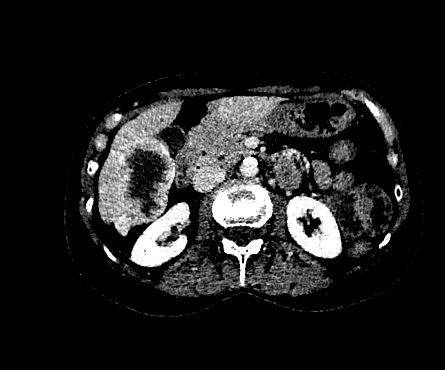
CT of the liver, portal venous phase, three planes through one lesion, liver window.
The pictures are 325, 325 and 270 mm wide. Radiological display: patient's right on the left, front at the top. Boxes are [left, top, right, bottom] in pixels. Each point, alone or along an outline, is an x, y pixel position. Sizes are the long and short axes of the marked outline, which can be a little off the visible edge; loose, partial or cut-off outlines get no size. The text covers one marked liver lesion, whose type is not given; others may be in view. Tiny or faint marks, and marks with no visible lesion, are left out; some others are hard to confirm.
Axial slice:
Ovoid hypoattenuating lesion in the right liver lobe, about 5.4 x 3.6 cm. It measures about 50 HU against about 120 HU in the liver around it. It enhances only in part. Outline: 141,143 157,143 160,145 168,154 171,169 173,172 173,178 167,189 166,201 163,207 156,214 150,216 139,214 127,207 123,203 120,195 121,183 127,168 126,159 128,155.
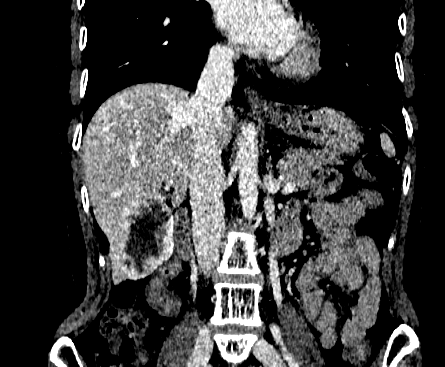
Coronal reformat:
6.0 x 3.9 cm overall. Outline: 149,201 171,209 168,218 173,224 168,229 172,240 168,244 172,250 145,278 129,278 128,267 120,260 128,239 122,219 130,205.
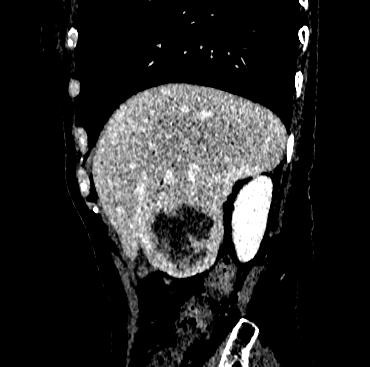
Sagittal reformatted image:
Location on the image: (179, 237).
Summary: Ovoid hypoattenuating lesion in the right liver lobe.